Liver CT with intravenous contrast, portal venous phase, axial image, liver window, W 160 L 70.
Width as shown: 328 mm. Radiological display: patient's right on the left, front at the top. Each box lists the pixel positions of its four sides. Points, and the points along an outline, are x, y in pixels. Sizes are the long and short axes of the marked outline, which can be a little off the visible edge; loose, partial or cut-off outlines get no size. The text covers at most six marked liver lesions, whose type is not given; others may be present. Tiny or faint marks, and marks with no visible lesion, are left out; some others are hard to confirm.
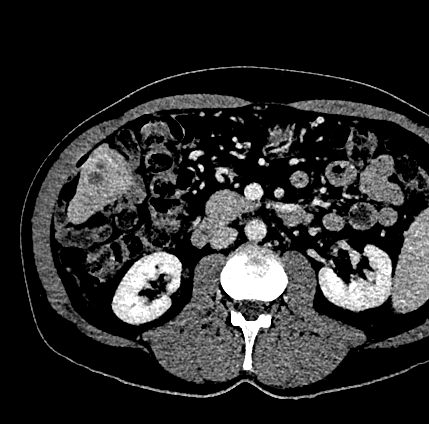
- Findings: Hypoattenuating lesion in the right lobe. It is larger on the slices above.
- Appearance: It measures about 60 HU against about 85 HU in the liver around it.
- Position: It lies at (99, 177).
- Impression: Hypoattenuating lesion in the right lobe on this slice.